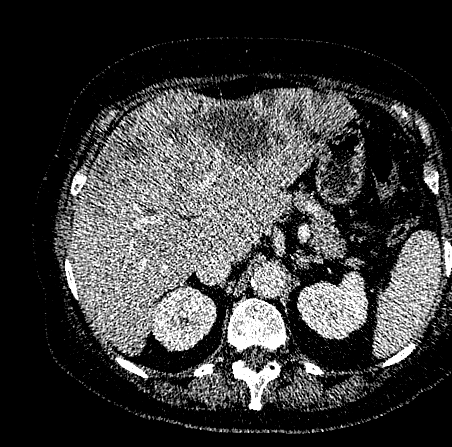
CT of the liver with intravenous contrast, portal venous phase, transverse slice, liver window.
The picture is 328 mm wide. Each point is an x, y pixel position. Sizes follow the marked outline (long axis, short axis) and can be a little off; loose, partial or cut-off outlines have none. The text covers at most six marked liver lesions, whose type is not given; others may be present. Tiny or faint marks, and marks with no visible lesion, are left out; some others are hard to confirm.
On this image: This slice shows at least four marked areas, which belong to at least three liver lesions. (1a) Large lobulated hypoattenuating, poorly enhancing part mostly in the left hepatic lobe, abutting the liver capsule, at (245, 130). (1b) Hypoattenuating part, mainly in the right lobe, at (117, 164). (2) Mildly hypoattenuating lesion, in the liver, at (181, 180). (3) Hypoattenuating, poorly enhancing lesion, in the left lobe, at (295, 114). Part 1a is hypoattenuating to the liver parenchyma by about 40 HU (45 versus 85 HU). It could be a cluster of lesions or two adjacent lesions that have merged.
Conclusion: Multiple liver lesions in both lobes. All are hypoattenuating to the liver.